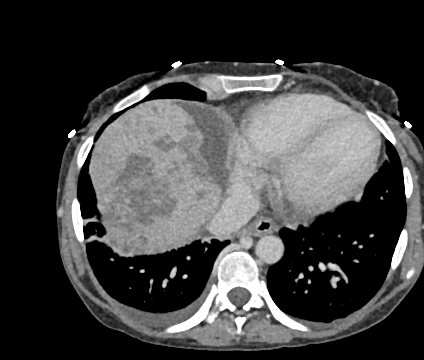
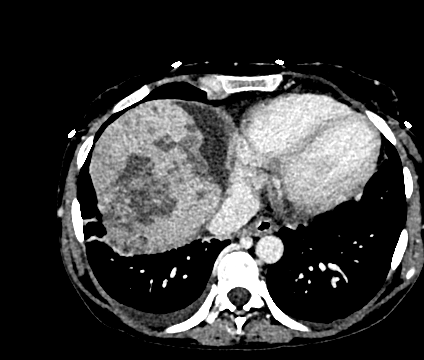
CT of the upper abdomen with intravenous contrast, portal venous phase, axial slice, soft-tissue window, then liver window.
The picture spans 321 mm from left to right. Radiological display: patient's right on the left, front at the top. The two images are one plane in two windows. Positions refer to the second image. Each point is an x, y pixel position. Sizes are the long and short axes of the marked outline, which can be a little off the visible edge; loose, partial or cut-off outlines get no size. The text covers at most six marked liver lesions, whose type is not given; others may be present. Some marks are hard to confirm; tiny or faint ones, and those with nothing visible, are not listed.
- Findings: This slice shows at least three marked liver lesions. (1) Large hypoattenuating lesion mainly in the right lobe, at (137, 198). (2) 9 mm hypoattenuating lesion in the liver, at (200, 195). (3) 5 mm hypoattenuating focal lesion in the liver, at (154, 108). Lesion 3 is too small to characterize.
- Appearance: Lesion 1's attenuation is about 60 HU; the adjacent liver is about 95 HU. It enhances only in part, measuring from about 30 to 95 HU. It may consist of adjoining lesions.
- Impression: Multiple liver lesions. All are hypoattenuating to the liver.